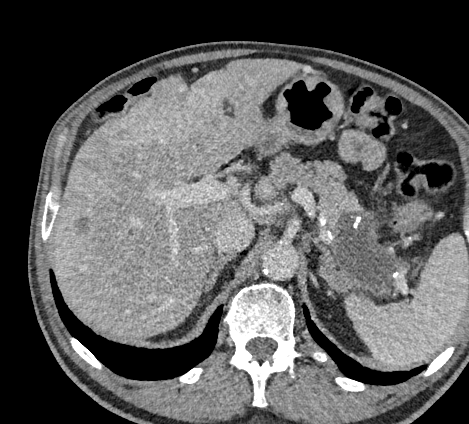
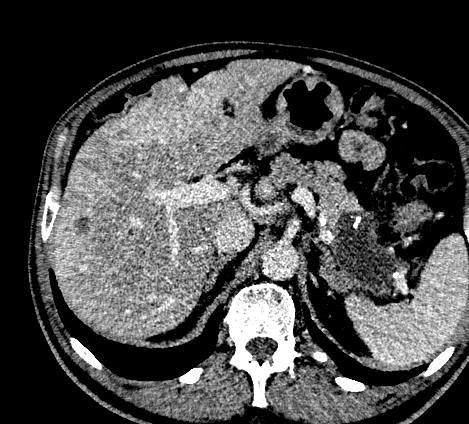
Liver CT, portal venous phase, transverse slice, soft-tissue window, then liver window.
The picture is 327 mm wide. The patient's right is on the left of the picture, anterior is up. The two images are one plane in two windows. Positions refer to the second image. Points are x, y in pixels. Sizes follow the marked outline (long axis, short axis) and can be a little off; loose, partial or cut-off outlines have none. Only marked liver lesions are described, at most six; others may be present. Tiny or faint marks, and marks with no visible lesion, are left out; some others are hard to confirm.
This slice shows at least two marked liver lesions. (1) Mass, in the liver, at (170, 93). It is larger on the slices above. (2) 12 by 11 mm round hypoattenuating lesion in the right liver lobe, at (82, 224).